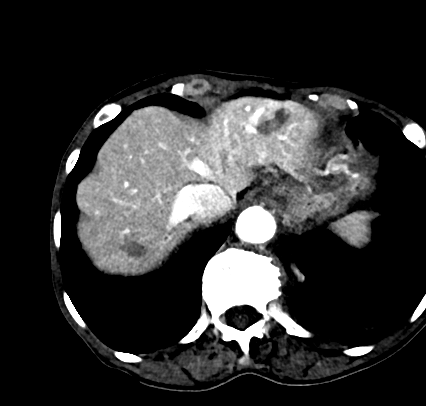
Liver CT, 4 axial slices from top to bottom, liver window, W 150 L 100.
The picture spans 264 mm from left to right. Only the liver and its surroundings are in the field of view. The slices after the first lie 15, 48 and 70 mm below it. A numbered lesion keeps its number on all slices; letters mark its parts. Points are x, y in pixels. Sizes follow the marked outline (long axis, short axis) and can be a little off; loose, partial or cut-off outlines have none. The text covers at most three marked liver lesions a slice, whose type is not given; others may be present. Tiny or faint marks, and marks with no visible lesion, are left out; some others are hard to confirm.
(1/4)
Two marked liver lesions are seen on this slice. (1) Hypoattenuating focal lesion, 21 x 11 mm, in the left hepatic lobe, at (267, 125). (2) Hypoattenuating lesion in the right liver lobe, toward the back, at (135, 249). It is larger on the slices below. Lesion 1's attenuation is about 85 HU; the adjacent liver is about 135 HU.
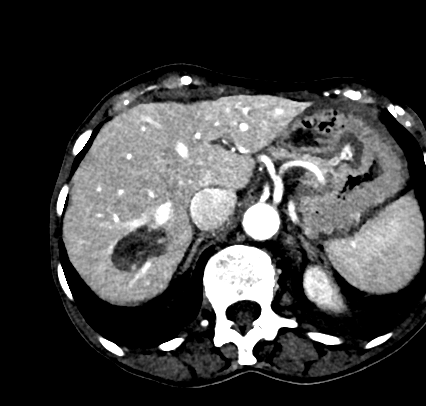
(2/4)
(2) An oval hypoattenuating mass lesion is seen in the right hepatic lobe; it measures about 37 x 22 mm on this slice. It is hypoattenuating to the liver parenchyma by about 70 HU (55 versus 125 HU). Its margin is well defined.
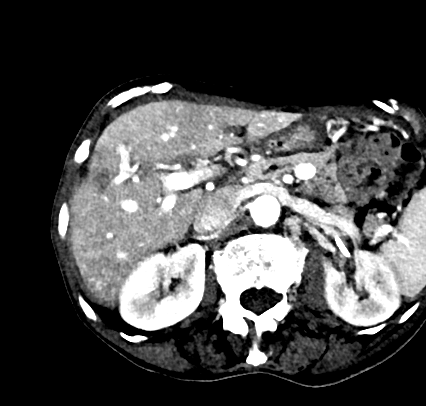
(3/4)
(3) A rounded hypoattenuating lesion is seen in the liver; it measures about 14 x 12 mm on this slice. It measures about 85 HU against about 120 HU in the liver around it. Position: (102, 179).
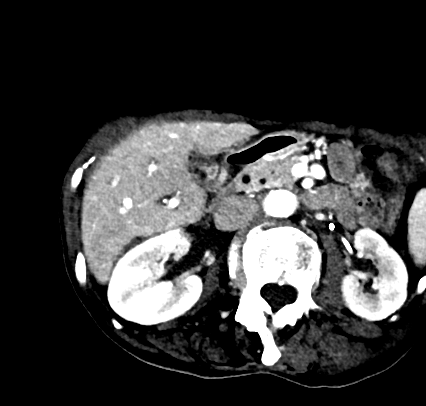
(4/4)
No focal liver lesion is marked on this slice.
Conclusion: Three liver lesions are marked in the scan in both lobes. The largest has a longest axial diameter of 37 mm over all slices, spans 28 mm from top to bottom and holds about 12 mL. Total marked lesion volume is about 15 mL.